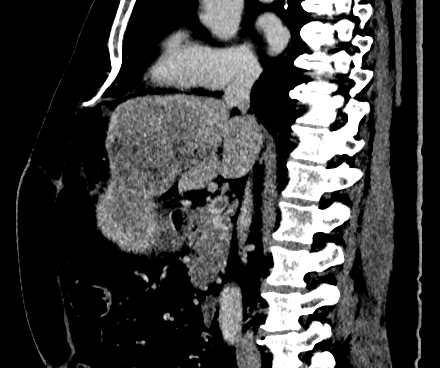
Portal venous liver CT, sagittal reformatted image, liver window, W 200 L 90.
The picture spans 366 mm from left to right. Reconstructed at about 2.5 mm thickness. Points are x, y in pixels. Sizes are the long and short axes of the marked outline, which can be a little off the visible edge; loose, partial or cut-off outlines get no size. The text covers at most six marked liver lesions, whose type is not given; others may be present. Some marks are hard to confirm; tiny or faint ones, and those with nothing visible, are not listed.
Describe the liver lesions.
There is a large hypoattenuating lesion in the left lobe.
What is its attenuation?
It measures about 75 HU against about 100 HU in the liver around it. It may consist of adjoining lesions.
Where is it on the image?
Location on the image: (149, 132).